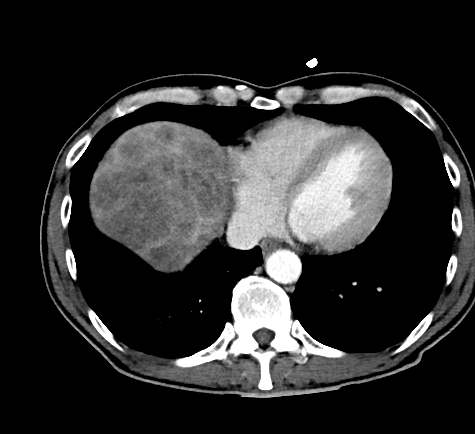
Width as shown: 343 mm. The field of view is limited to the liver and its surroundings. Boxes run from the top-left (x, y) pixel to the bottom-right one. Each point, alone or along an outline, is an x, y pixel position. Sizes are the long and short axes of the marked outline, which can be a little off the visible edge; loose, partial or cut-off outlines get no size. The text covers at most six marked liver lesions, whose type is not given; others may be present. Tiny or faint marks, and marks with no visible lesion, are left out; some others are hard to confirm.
CT of the upper abdomen, axial image, liver window, W 200 L 70.
A large heterogeneous lesion is seen mostly in the right hepatic lobe, abutting the liver capsule. Location on the image: (153, 198).